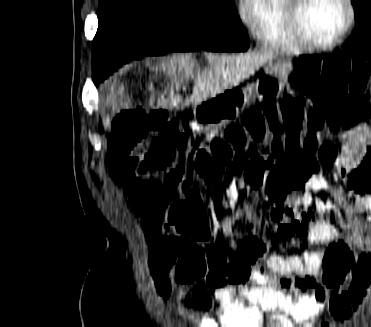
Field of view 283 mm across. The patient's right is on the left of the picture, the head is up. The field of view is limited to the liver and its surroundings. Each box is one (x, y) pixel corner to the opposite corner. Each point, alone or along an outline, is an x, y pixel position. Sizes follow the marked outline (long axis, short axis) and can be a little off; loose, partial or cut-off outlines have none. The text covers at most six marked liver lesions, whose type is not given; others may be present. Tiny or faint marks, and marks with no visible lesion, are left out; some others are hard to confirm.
CT of the liver, portal venous phase, coronal reformatted image, liver window.
This plane shows two marked liver lesions. (1) Hypoattenuating lesion in the liver, subcapsular, at (143, 84). (2) Hypoattenuating lesion, in the liver, subcapsular, at (199, 62). Lesion 1 measures about 55 HU against about 100 HU in the liver around it. It enhances only in part, measuring from about 30 to 100 HU.